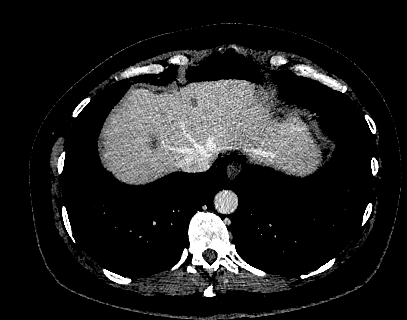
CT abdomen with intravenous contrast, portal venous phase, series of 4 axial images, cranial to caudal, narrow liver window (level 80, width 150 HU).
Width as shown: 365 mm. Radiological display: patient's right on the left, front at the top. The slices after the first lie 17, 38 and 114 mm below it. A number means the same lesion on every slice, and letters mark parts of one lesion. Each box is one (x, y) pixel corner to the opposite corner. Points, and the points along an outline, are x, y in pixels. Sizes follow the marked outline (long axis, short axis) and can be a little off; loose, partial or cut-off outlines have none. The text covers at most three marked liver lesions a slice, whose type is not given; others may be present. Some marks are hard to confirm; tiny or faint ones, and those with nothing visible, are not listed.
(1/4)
Two focal liver lesions are marked on this slice. (1) 14 by 11 mm hypoattenuating lesion in the liver, within (148, 135) to (159, 149). (2) Hypoattenuating lesion, 8 mm, in the left liver lobe, within (190, 98) to (197, 106). Lesion 2 is too small to characterize. Lesion 1 is hypoattenuating to the liver parenchyma by about 30 HU (65 versus 95 HU).
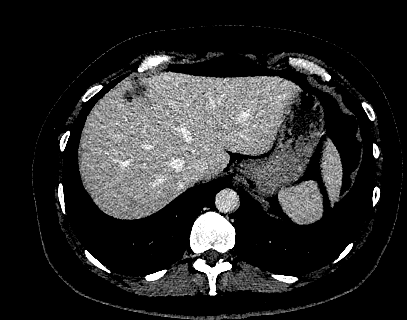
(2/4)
(3) This slice shows a hypoattenuating, poorly enhancing focal lesion in the liver, about 23 by 18 mm. Its attenuation is about 50 HU; the adjacent liver is about 90 HU. Location on the image: (124, 80) to (147, 101).
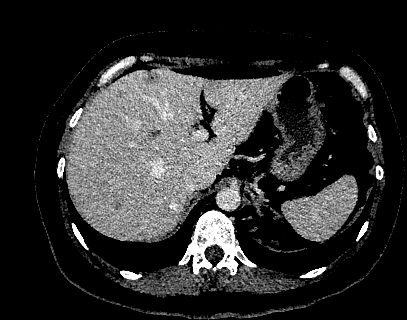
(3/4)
This slice shows at least two marked liver lesions. (4) 14 by 11 mm hypoattenuating focal lesion in the liver, within (145, 72) to (159, 83). (5) Hypoattenuating lesion, 9 by 7 mm, in the liver, within (150, 130) to (159, 137). Lesion 4's attenuation is about 75 HU; the adjacent liver is about 100 HU.
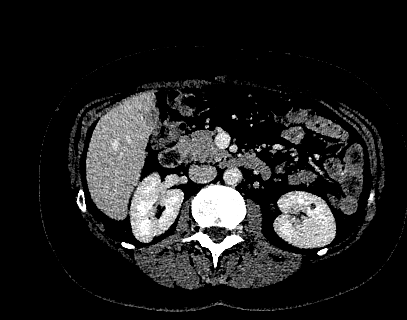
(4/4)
(6) Oval hypoattenuating lesion in the liver, subcapsular, about 15 by 9 mm. It measures about 65 HU against about 90 HU in the liver around it. Location on the image: (147, 109) to (157, 124).
Summary: Six marked liver lesions are seen on these slices. The largest has a longest axial diameter of 23 mm over all slices, spans 18 mm from top to bottom and holds about 3.4 mL.